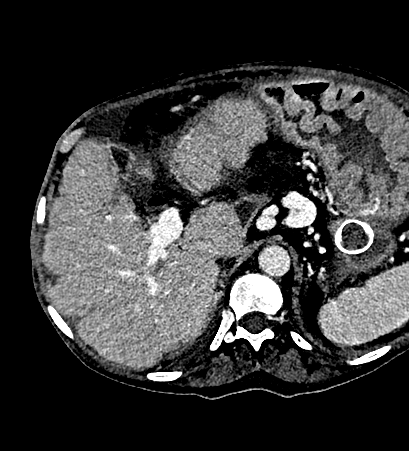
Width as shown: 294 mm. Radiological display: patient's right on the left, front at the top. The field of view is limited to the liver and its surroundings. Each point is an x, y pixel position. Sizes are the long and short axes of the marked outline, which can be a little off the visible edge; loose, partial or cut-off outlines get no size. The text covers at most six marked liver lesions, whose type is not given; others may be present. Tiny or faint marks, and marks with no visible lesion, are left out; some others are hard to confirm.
CT abdomen with intravenous contrast, portal venous phase, axial image, liver window, W 160 L 80.
This slice shows a hypoattenuating lesion in the liver. Location on the image: (243, 214).